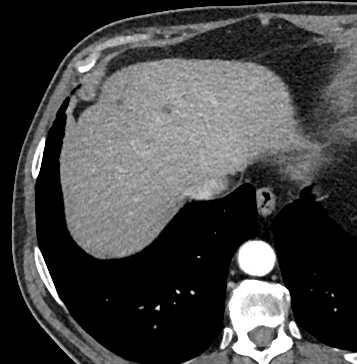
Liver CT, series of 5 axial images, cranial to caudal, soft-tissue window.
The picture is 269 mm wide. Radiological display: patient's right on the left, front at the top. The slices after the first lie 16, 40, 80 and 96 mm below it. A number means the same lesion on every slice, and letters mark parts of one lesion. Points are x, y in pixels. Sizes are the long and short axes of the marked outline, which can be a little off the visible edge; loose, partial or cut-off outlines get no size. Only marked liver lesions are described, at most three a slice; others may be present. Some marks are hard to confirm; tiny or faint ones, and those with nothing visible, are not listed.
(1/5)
Two focal liver lesions are marked on this slice. (1) Hypoattenuating focal lesion, 7 mm, in the liver, at (166, 109). (2) Hypoattenuating lesion, 6 mm, in the right hepatic lobe, anteriorly, at (119, 102). At this size, both are too small to characterize.
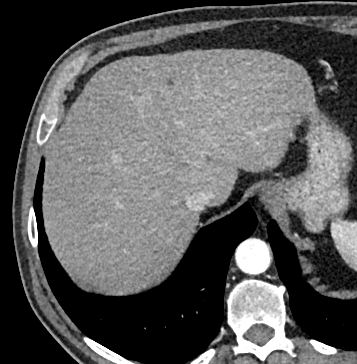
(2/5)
(3) A hypoattenuating focal lesion is seen in the liver; it measures about 4 mm on this slice. At this size it is too small to characterize. Location on the image: (170, 82).
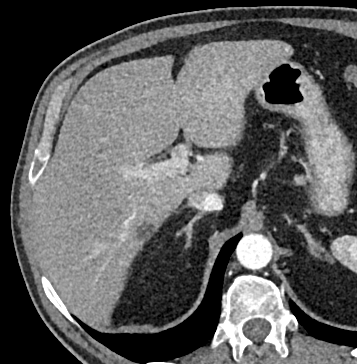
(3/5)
(4) Hypoattenuating lesion in the right liver lobe, subcapsular, about 16 by 11 mm. Its attenuation is about 5 HU; the adjacent liver is about 80 HU. It is well circumscribed.
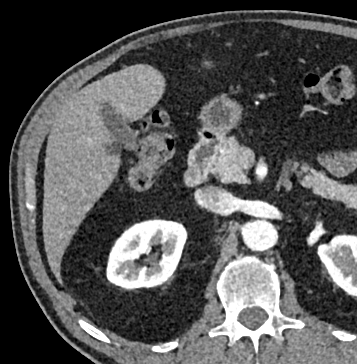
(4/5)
(5) A hypoattenuating focal lesion is seen in the right lobe, subcapsular; it measures about 12 by 10 mm on this slice. It is hypoattenuating to the liver parenchyma by about 75 HU (0 versus 75 HU). It is well defined. Position: (111, 148).
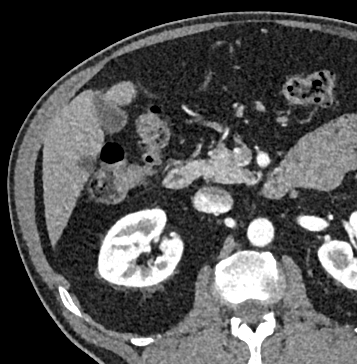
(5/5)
(6) Hypoattenuating lesion in the right lobe, abutting the liver capsule, about 11 by 11 mm. It is hypoattenuating to the liver parenchyma by about 75 HU (-5 versus 70 HU). It lies at (84, 162).
Impression: Six marked liver lesions are seen on these slices. The largest is 1.4 x 1.3 x 1.2 cm in extent (transverse x anteroposterior x craniocaudal), about 1.1 mL.